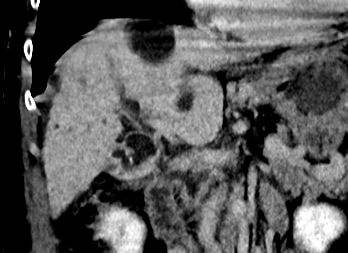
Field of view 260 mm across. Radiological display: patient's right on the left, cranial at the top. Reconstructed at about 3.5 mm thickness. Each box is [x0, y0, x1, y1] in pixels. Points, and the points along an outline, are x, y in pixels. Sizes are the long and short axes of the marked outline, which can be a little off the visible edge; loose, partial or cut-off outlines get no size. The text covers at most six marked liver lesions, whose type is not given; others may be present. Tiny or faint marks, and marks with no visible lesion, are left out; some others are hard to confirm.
Portal venous abdominal CT, coronal reconstruction, liver window, W 160 L 80.
Description: Three focal liver lesions are marked on this plane. (1) 4.1 x 3.2 cm hypoattenuating focal lesion in the liver, abutting the liver capsule, within [126, 20, 173, 65]. (2) Hypoattenuating lesion in the liver, at (184, 103). (3) 0.3 cm hypoattenuating lesion in the right liver lobe, within [55, 124, 58, 127]. At this size, lesion 3 is too small to characterize. Lesion 1 is hypoattenuating to the liver parenchyma by about 85 HU (10 versus 95 HU). Its attenuation is heterogeneous.
Conclusion: Multiple liver lesions. All are hypoattenuating to the liver.